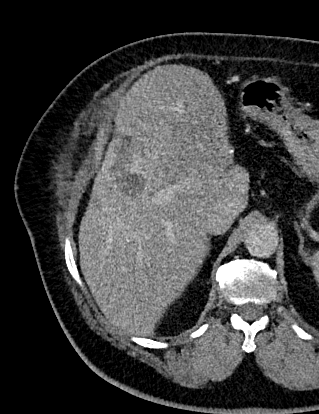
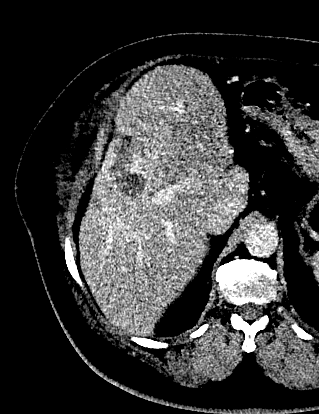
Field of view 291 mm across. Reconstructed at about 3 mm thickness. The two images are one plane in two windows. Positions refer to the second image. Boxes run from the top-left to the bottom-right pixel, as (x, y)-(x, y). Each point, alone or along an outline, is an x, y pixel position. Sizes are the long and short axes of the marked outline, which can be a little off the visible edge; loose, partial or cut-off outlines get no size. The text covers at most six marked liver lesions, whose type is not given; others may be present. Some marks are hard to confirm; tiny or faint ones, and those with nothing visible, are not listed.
Liver CT, transverse slice, shown in an abdominal window and a narrow liver window.
This slice shows a hypoattenuating mass in the right liver lobe. This slice passes near its lower end. Its attenuation is about 40 HU; the adjacent liver is about 80 HU. Its outline is notched, as when neighboring lesions touch. Position: (131, 184).